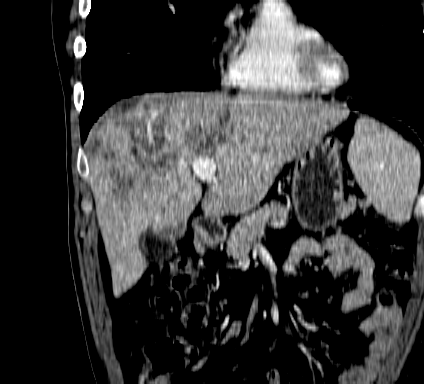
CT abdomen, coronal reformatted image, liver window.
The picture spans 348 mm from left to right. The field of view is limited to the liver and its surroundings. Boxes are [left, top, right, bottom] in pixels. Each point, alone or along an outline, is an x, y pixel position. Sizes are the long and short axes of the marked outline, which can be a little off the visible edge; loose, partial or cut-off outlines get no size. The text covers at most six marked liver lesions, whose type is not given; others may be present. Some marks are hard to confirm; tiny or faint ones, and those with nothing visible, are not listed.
- Findings: There are at least five marked areas on this plane; they are parts of at least two liver lesions. (1a) Lobulated hypoattenuating part mainly in the right lobe, at (147, 134). (1b) Hypoattenuating part, 4.9 x 2.7 cm overall, in the liver, outline 226,104 231,110 232,121 235,122 234,130 225,142 215,146 211,154 194,154 186,145 185,134 190,128 212,128 217,121 217,116. (1c) 2.3 x 2.1 cm hypoattenuating part in the right lobe, outline 112,171 119,171 119,173 122,174 123,177 134,177 134,185 129,194 114,194. (2) Hypoattenuating lesion, in the liver, at (171, 231). (1d) Hypoattenuating part in the right liver lobe, at (108, 154).
- Appearance: Part 1a's attenuation is about 75 HU; the adjacent liver is about 100 HU. It is heterogeneous, ranging from about 50 to 115 HU. It could be a cluster of lesions or two adjacent lesions that have merged.
- Impression: Multiple liver lesions. All are hypoattenuating to the liver.